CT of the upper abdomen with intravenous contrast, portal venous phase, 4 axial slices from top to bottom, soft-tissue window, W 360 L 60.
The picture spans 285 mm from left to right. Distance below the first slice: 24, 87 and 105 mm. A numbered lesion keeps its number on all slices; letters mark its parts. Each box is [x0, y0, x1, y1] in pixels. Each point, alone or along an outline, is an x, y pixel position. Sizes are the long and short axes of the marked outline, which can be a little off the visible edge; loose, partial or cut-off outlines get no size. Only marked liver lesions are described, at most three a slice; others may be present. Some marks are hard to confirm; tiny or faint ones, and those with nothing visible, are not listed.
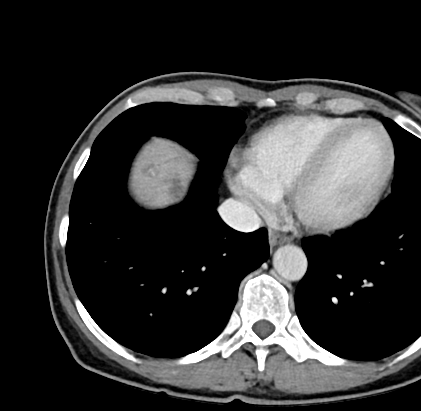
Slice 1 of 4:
(1) Hypoattenuating, poorly enhancing focal lesion in the liver. It is larger on the slices below. It measures about 50 HU against about 100 HU in the liver around it. Location on the image: (174, 183).
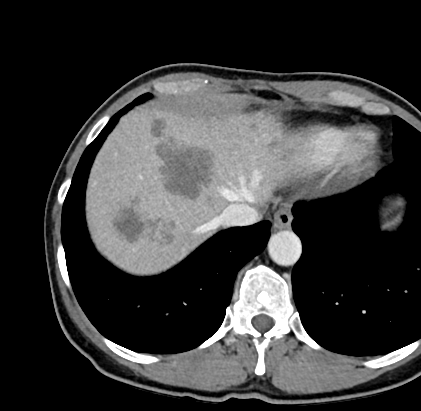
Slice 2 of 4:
Four marked liver lesions are seen on this slice. (1) 4.5 x 3.9 cm rounded poorly enhancing, hypoattenuating lesion in the liver, within [155, 140, 212, 198]. (2) Poorly enhancing, hypoattenuating mass, in the right liver lobe, at (128, 222). (3) 1.2 x 1.0 cm hypoattenuating, poorly enhancing lesion in the liver, within [151, 119, 165, 136]. Lesion 1 measures about 55 HU against about 115 HU in the liver around it.
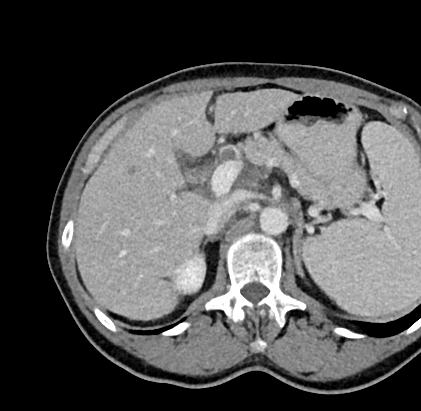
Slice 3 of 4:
(4) Hypoattenuating lesion in the right liver lobe. This slice passes near its upper end. Location on the image: (132, 170).
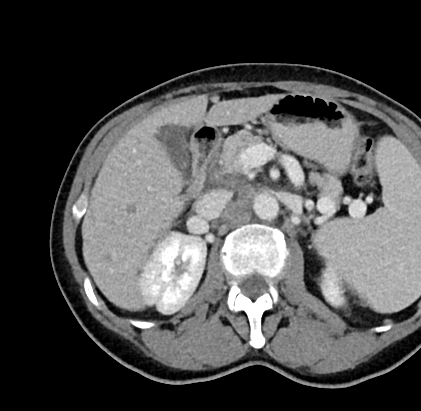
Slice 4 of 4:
Two marked liver lesions are seen on this slice. (5) Hypoattenuating lesion in the right lobe, at (131, 209). It is larger on the slices below. (6) Hypoattenuating lesion, 0.4 cm, in the right liver lobe, posteriorly, within [105, 255, 109, 259]. At this size, lesion 6 is too small to characterize.
Impression: Seven marked liver lesions are seen on these slices in both lobes.